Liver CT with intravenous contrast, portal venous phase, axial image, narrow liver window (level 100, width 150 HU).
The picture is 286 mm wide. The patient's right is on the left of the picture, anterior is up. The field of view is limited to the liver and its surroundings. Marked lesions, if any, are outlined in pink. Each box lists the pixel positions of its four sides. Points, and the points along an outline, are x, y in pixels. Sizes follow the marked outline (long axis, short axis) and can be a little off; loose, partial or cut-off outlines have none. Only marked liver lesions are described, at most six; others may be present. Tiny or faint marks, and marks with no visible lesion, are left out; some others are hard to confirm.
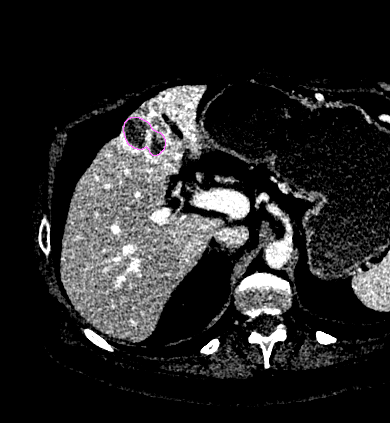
A hypoattenuating lesion is seen mainly in the right lobe; it measures about 34 x 20 mm on this slice. Its attenuation is about 55 HU; the adjacent liver is about 120 HU. It enhances only in part, measuring from about 30 to 145 HU. Its margin is well defined.